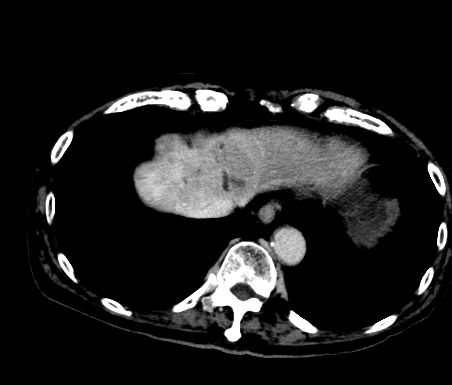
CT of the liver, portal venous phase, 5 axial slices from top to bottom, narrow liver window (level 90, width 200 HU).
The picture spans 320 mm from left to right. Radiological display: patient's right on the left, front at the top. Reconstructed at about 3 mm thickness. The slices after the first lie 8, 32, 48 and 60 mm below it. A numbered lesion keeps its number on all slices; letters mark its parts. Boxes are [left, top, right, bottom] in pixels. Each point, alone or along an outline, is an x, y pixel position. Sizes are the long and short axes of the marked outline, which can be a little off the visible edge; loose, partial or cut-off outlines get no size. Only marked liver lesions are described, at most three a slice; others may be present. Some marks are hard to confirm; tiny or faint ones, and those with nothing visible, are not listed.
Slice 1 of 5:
(1) There is a large lesion with heterogeneous enhancement in the liver. Its values run from about 70 to 135 HU. Location on the image: (221, 171).
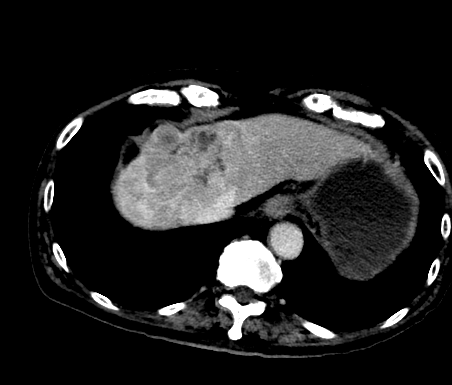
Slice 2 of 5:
(1) There is a large lesion with heterogeneous contrast enhancement in the liver. It ranges from about 70 to 130 HU. Location on the image: (181, 174).
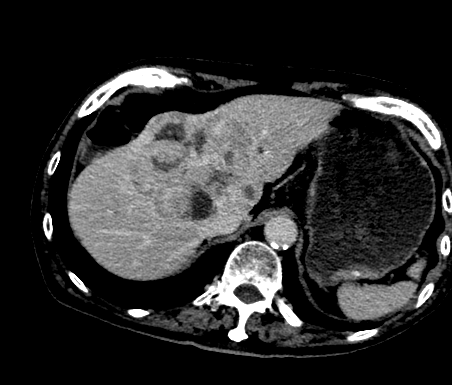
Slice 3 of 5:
Two marked liver lesions are seen on this slice. (1) Large lesion with heterogeneous enhancement, in the liver, at (189, 162). (2) 1.0 x 0.8 cm poorly enhancing, hypoattenuating lesion in the liver, within [243, 186, 254, 198]. Lesion 1 enhances only in part, measuring from about 30 to 120 HU.
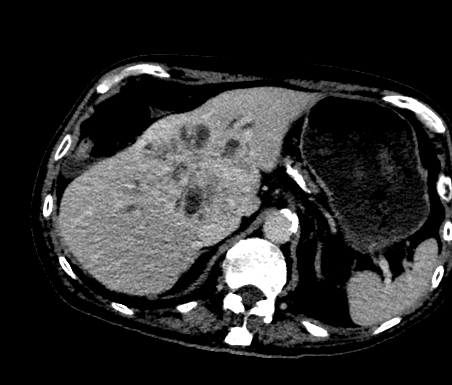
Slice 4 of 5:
(1) Large hypoattenuating lesion in the liver. Its attenuation is about 90 HU; the adjacent liver is about 110 HU. It is partially enhancing, ranging from about 35 to 120 HU. Location on the image: (203, 163).
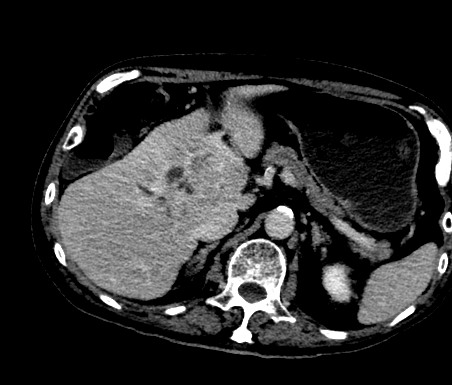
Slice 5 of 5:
(1) This slice shows a lesion with heterogeneous enhancement in the liver. It is larger on the slices above. It ranges from about 45 to 125 HU. It lies at (196, 173).
Impression: These slices show two marked liver lesions in both lobes.